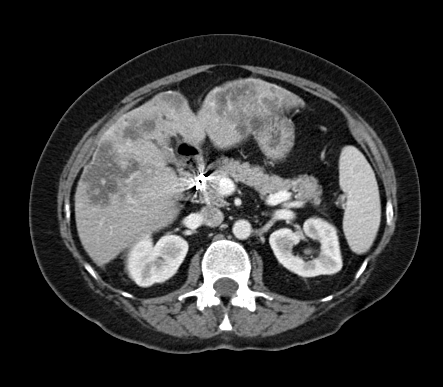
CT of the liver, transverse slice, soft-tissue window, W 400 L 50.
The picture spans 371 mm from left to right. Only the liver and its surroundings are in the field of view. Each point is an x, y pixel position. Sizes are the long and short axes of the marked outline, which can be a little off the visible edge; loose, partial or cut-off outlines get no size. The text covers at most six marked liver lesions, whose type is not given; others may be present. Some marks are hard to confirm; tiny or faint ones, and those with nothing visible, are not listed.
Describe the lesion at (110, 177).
Hypoattenuating mass mainly in the right lobe, about 90 x 48 mm overall. It measures about 45 HU against about 110 HU in the liver around it. It is heterogeneous, ranging from about 20 to 105 HU. Its outline is notched, as when neighboring lesions touch.
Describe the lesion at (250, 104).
Hypoattenuating lesion in the left hepatic lobe, subcapsular. Its attenuation is about 70 HU; the adjacent liver is about 105 HU. Its attenuation is heterogeneous, from about 25 to 115 HU.
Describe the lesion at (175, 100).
Ovoid hypoattenuating lesion mainly in the left lobe, subcapsular, about 20 x 13 mm. It measures about 55 HU against about 110 HU in the liver around it.